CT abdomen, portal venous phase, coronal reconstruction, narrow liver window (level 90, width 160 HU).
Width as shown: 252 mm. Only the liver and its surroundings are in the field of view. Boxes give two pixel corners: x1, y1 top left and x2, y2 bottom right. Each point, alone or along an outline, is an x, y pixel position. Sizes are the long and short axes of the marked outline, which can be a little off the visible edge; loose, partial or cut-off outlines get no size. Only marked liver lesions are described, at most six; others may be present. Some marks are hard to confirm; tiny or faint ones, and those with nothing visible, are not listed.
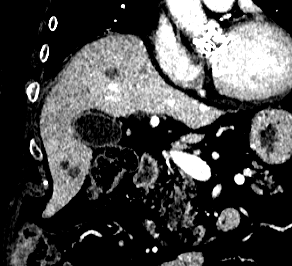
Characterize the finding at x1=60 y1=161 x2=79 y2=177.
Poorly enhancing, hypoattenuating lesion in the right hepatic lobe, about 20 by 11 mm. It measures about 45 HU against about 110 HU in the liver around it. It is well circumscribed.
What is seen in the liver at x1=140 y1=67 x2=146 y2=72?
Hypoattenuating focal lesion in the liver, about 7 by 5 mm.
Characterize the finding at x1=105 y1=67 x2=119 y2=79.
Hypoattenuating lesion in the right hepatic lobe, about 13 by 11 mm. It measures about 65 HU against about 120 HU in the liver around it. It is well defined.